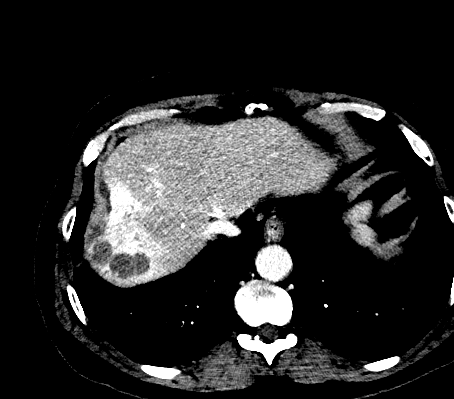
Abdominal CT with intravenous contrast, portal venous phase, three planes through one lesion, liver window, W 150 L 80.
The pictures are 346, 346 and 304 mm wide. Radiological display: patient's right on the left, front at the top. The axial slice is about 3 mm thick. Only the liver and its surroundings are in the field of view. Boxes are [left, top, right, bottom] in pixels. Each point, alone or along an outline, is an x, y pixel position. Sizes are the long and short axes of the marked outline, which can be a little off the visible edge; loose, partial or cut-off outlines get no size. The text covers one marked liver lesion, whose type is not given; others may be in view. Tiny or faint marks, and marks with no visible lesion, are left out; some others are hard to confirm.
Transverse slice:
A lobulated hypoattenuating mass lesion is seen in the right lobe, posteriorly. Its attenuation is about 60 HU; the adjacent liver is about 125 HU. It could be a cluster of lesions or two adjacent lesions that have merged. Position: (124, 267).
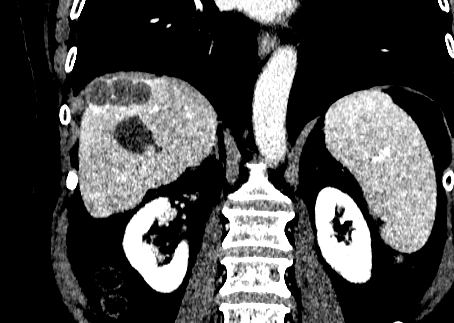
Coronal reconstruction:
50 x 22 mm. Position: [86, 77, 150, 105].
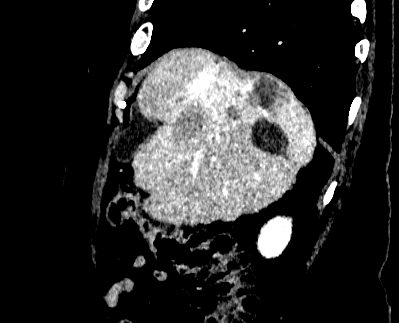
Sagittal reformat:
30 x 27 mm. Position: [252, 75, 286, 112].
Impression: Lobulated hypoattenuating mass lesion in the right lobe.